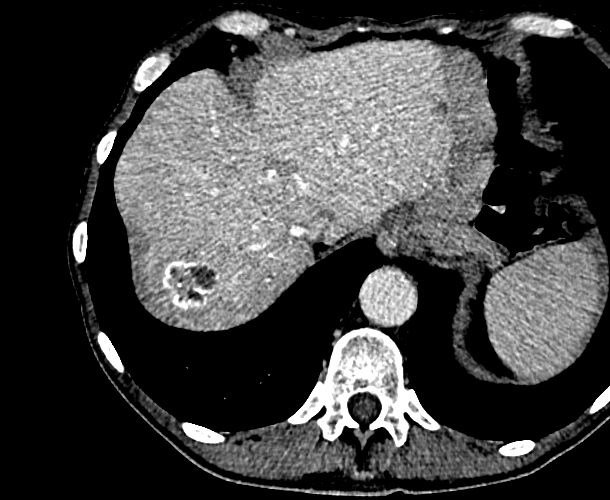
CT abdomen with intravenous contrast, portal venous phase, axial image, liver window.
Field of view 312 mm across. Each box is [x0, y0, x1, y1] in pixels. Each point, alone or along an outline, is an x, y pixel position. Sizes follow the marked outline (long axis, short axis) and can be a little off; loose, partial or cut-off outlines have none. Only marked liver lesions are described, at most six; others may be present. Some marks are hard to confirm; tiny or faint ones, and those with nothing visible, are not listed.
FINDINGS: This slice shows two marked liver lesions. (1) 28 x 24 mm rounded heterogeneous lesion in the right hepatic lobe, outline 179,264 205,267 213,274 214,282 206,297 194,307 173,307 165,299 163,293 164,277 172,266. (2) 8 mm hypoattenuating focal lesion in the left hepatic lobe, outline 440,101 444,102 448,108 443,115 437,114 434,109 435,105.
IMPRESSION: Multiple liver lesions in both lobes, up to 2.8 cm here.